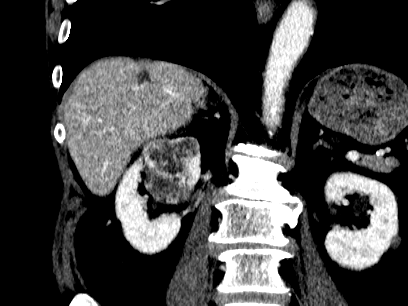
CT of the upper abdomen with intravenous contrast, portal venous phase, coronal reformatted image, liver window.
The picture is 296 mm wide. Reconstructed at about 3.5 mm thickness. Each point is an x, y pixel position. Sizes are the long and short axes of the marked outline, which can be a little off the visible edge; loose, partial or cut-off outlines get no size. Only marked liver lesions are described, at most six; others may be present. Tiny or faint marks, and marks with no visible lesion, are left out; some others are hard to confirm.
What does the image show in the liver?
This plane shows a poorly enhancing, hypoattenuating lesion in the right liver lobe, about 11 x 9 mm.
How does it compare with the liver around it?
It measures about 45 HU against about 100 HU in the liver around it. It is well circumscribed.
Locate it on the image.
It lies at (142, 77).